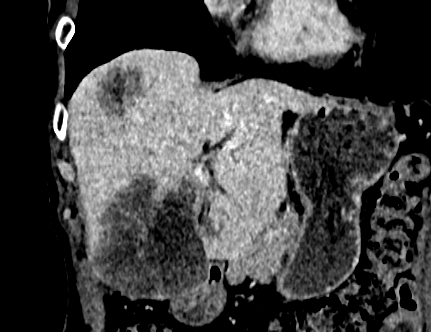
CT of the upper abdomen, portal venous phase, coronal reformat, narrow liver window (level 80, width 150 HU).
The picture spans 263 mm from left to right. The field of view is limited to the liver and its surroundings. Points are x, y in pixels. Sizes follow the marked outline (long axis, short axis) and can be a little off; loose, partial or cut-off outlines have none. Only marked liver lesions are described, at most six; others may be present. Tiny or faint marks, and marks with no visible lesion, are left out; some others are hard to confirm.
Findings: Two focal liver lesions are marked on this plane. (1) Large hypoattenuating mass in the liver, at (152, 245). (2) 34 by 25 mm oval hypoattenuating lesion in the right hepatic lobe, at (119, 89). Lesion 1's attenuation is about 40 HU; the adjacent liver is about 100 HU. It is partially enhancing, ranging from about 15 to 75 HU.
Conclusion: Multiple liver lesions.